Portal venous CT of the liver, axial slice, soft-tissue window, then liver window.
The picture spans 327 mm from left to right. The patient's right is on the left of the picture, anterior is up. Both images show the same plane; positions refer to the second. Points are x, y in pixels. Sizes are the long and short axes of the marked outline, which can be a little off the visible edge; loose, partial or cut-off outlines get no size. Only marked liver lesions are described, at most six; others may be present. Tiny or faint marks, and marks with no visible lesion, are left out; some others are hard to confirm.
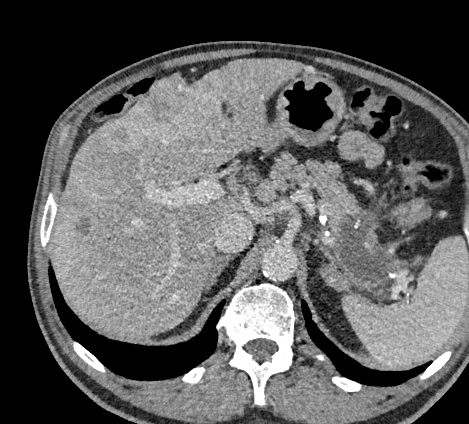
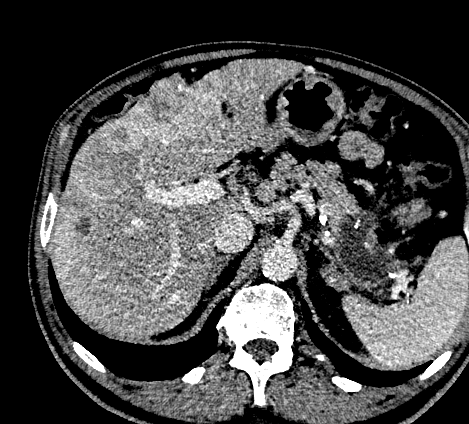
Description: There are four marked areas on this slice; they are parts of three liver lesions. (1) Mildly hypoattenuating mass lesion, in the liver, at (169, 96). (2a) Faintly hypoattenuating part, in the right hepatic lobe, at (106, 157). (3) 13 by 11 mm rounded hypoattenuating lesion in the right lobe, at (83, 225). (2b) Rounded hypoattenuating part, 11 by 10 mm, in the right hepatic lobe, at (120, 136). Lesion 1 is hypoattenuating to the liver parenchyma by about 15 HU (85 versus 100 HU).
Summary: Multiple liver lesions. All are hypoattenuating to the liver.